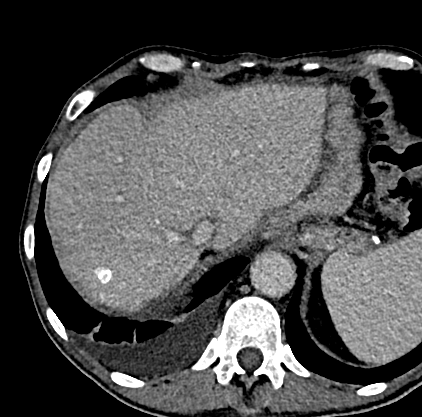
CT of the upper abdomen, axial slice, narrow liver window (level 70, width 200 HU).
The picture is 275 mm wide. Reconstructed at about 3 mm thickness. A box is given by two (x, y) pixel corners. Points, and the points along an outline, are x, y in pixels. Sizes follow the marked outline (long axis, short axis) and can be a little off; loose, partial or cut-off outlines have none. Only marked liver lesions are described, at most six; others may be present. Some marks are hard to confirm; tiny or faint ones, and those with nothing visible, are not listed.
A rounded hyperattenuating focal lesion is seen in the right liver lobe, toward the back. This slice passes near its lower end. Position: (104, 274).